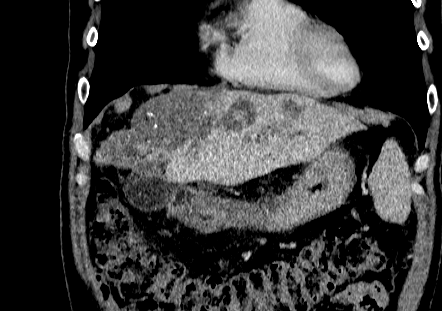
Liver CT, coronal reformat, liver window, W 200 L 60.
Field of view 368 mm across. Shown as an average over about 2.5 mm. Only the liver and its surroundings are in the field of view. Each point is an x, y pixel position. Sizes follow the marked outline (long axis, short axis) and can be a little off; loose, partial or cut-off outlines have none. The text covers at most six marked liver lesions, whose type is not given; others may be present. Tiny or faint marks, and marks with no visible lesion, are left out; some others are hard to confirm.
Findings: This plane shows at least two marked areas that join into one lesion outside it. (1a) Large hypoattenuating part, in the liver, at (183, 121). (1b) Hypoattenuating part, 18 by 14 mm, in the left hepatic lobe, at (291, 109). Part 1a's attenuation is about 45 HU; the adjacent liver is about 80 HU. It could be a cluster of lesions or two adjacent lesions that have merged.